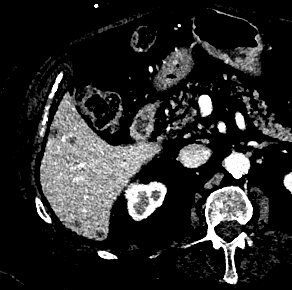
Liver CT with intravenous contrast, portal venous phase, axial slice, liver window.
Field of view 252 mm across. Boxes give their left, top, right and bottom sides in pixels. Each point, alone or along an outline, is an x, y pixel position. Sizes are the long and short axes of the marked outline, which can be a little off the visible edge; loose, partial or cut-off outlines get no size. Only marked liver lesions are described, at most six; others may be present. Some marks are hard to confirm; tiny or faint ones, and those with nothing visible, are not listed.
FINDINGS: This slice shows four marked liver lesions. (1) 9 mm hypoattenuating lesion in the right hepatic lobe, abutting the liver capsule, outline (52, 128) (56, 128) (58, 130) (58, 134) (55, 137) (49, 134) (49, 131). (2) Hypoattenuating lesion in the right hepatic lobe, toward the back, at (99, 233). This slice passes near its lower end. (3) Hypoattenuating lesion, 7 mm, in the right lobe, outline (73, 137) (75, 140) (73, 143) (70, 143) (68, 139). (4) 6 mm hypoattenuating lesion in the right lobe, toward the back, within left=73, top=221, right=79, bottom=226. At this size, lesions 1, 3 and 4 are too small to characterize.
Impression: Multiple liver lesions in the right lobe, up to 9 mm here. All are hypoattenuating to the liver.